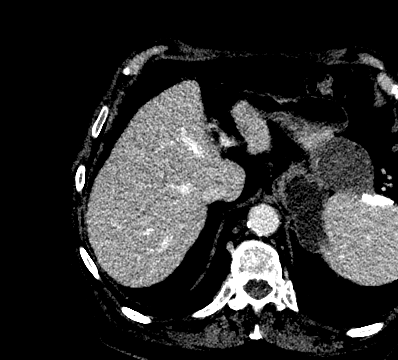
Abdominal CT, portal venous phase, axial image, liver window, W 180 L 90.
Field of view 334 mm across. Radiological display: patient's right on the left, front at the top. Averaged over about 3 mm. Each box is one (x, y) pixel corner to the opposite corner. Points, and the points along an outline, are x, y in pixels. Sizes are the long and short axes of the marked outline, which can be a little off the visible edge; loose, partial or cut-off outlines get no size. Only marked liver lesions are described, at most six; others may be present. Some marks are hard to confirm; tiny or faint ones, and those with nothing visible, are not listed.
FINDINGS: Hypoattenuating, poorly enhancing lesion in the left lobe, about 55 by 46 mm. Its attenuation is about 45 HU; the adjacent liver is about 110 HU. Its outline runs through 335,138 346,138 363,148 369,154 373,163 373,176 370,182 364,187 357,190 332,190 320,185 316,181 311,170 311,156 313,152 323,142.
Summary: Hypoattenuating, poorly enhancing lesion in the left lobe, 5.5 cm on this slice.